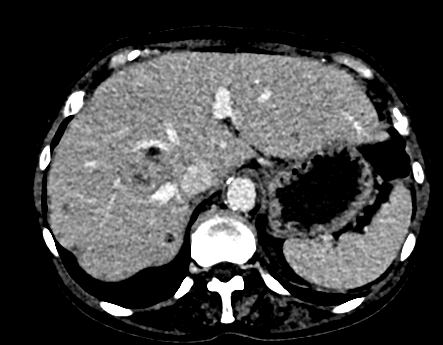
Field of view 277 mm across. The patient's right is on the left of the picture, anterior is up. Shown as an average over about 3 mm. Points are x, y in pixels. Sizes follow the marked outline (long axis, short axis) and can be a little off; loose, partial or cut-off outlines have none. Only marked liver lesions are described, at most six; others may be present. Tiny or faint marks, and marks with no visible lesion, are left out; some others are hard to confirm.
Portal venous liver CT, axial image, narrow liver window (level 90, width 150 HU).
Findings: This slice shows at least two marked liver lesions. (1) Hypoattenuating lesion mostly in the right hepatic lobe, at (146, 175). (2) Hypoattenuating lesion, 6 mm, in the liver, at (170, 238). Lesion 2 is too small to characterize. Lesion 1 is hypoattenuating to the liver parenchyma by about 20 HU (80 versus 100 HU).
Summary: Multiple liver lesions.